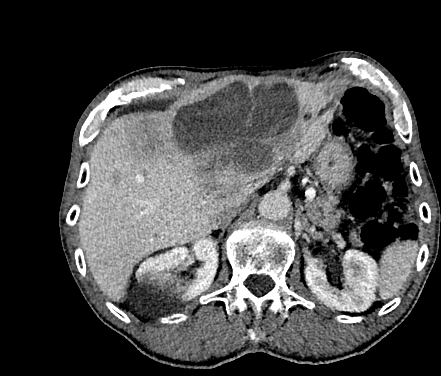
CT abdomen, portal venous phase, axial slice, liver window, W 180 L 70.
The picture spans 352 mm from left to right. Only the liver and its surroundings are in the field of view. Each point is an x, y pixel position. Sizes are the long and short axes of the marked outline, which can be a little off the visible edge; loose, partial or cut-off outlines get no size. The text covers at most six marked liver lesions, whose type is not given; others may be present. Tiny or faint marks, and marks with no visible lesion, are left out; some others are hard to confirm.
This slice shows three marked areas, which belong to two liver lesions. (1a) 111 by 83 mm poorly enhancing, hypoattenuating part mostly in the left hepatic lobe, at (234, 132). (1b) Faintly hypoattenuating part mainly in the right lobe, at (147, 142). (2) Ovoid hypoattenuating lesion in the right hepatic lobe, at (116, 178). It is larger on the slices above. Part 1a measures about 40 HU against about 85 HU in the liver around it.